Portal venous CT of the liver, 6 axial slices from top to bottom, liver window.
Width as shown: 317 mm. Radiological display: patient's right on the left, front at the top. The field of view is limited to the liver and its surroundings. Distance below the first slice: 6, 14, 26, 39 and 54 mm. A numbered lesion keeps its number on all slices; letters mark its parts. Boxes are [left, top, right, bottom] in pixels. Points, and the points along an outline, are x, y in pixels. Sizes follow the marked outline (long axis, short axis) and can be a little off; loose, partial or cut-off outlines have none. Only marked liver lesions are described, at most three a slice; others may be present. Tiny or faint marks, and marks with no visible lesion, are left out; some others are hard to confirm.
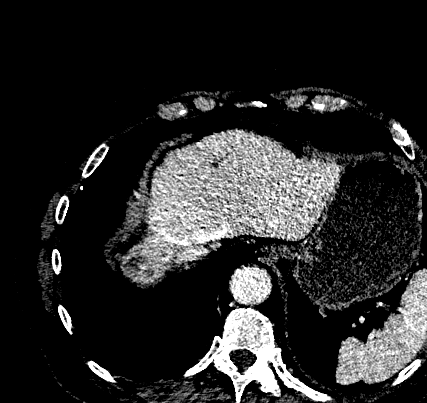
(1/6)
Two marked liver lesions are seen on this slice. (1) Hypoattenuating lesion, 2.2 x 1.7 cm, in the liver, within [126, 251, 153, 275]. (2) Hypoattenuating focal lesion in the liver, at (214, 164). Lesion 1's attenuation is about 70 HU; the adjacent liver is about 110 HU.
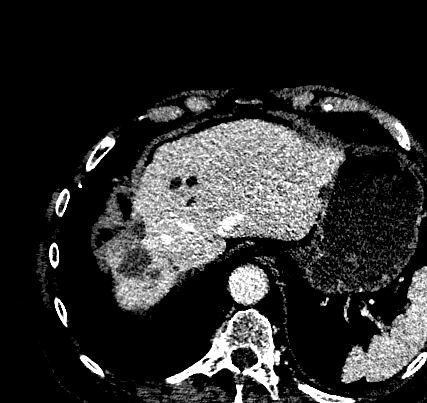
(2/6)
This slice shows at least four marked liver lesions. (1) Poorly enhancing, hypoattenuating lesion, 3.2 x 2.5 cm, in the liver, within [118, 246, 160, 278]. (3) 1.0 x 0.8 cm hypoattenuating focal lesion in the liver, within [170, 178, 180, 189]. (4) 0.8 cm hypoattenuating lesion in the liver, within [186, 177, 196, 185]. Lesion 4 is too small to characterize. Lesion 1 measures about 60 HU against about 125 HU in the liver around it. Its margin is well defined.
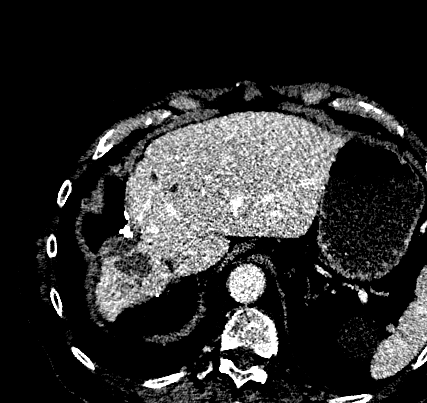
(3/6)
This slice shows three marked liver lesions. (1) Poorly enhancing, hypoattenuating lesion, 2.8 x 2.0 cm, in the liver, within [116, 250, 152, 277]. (3) Hypoattenuating lesion in the liver, at (174, 187). It is larger on the slices above. (5) Hypoattenuating focal lesion, 0.4 cm, in the liver, within [152, 175, 155, 178]. At this size, lesion 5 is too small to characterize. Lesion 1 is hypoattenuating to the liver parenchyma by about 60 HU (60 versus 120 HU). Its margin is well defined.
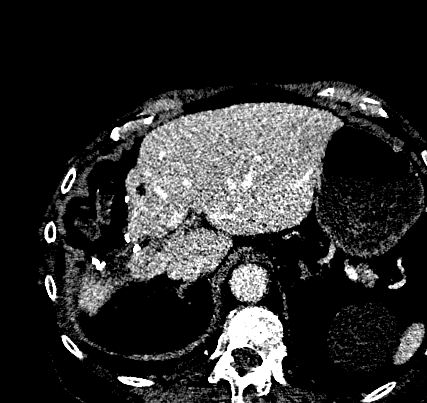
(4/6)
(6) There is a hypoattenuating focal lesion in the liver, measuring about 0.8 x 0.6 cm. At this size it is too small to characterize. It lies within [137, 185, 144, 194].
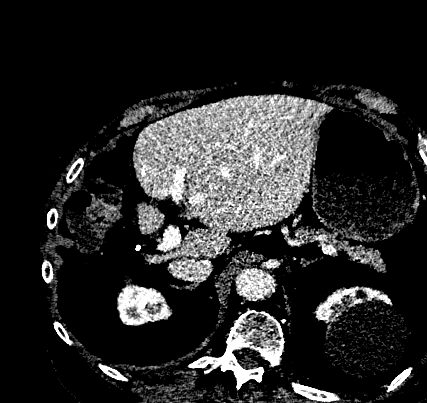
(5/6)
No liver lesion is outlined on this slice. The liver measures about 125 HU.
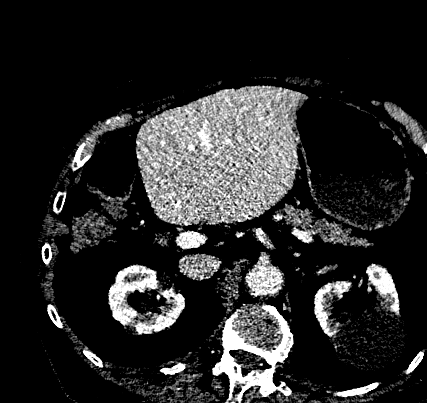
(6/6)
No liver lesion is outlined on this slice. Liver attenuation is about 125 HU.
Conclusion: Seven marked liver lesions are seen on these slices. The largest has a longest axial diameter of 35 mm over all slices, spans 29 mm from top to bottom and holds about 9.9 mL.